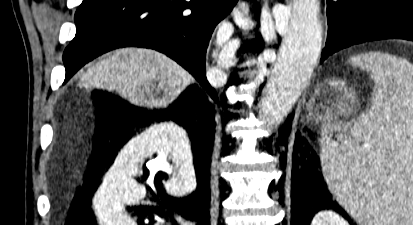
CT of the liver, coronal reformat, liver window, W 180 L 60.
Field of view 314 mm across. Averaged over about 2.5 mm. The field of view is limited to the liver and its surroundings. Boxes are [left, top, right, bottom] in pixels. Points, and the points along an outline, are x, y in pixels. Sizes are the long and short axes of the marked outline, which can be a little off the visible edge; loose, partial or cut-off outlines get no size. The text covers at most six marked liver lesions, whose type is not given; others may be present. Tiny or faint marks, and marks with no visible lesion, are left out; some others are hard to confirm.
There is a slightly hypoattenuating lesion in the right hepatic lobe. It is hypoattenuating to the liver parenchyma by about 15 HU (75 versus 90 HU). It could be a cluster of lesions or two adjacent lesions that have merged. Location on the image: (159, 85).